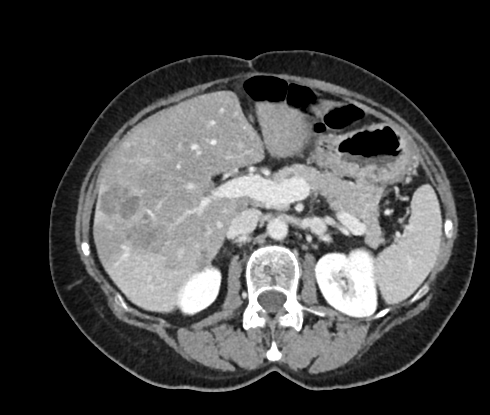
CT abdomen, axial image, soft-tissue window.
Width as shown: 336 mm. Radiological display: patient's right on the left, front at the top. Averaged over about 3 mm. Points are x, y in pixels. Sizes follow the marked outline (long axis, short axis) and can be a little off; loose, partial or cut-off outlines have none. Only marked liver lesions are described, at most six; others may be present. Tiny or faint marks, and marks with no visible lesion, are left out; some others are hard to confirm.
Description: A lobulated hypoattenuating mass is seen in the right lobe. Its attenuation is about 75 HU; the adjacent liver is about 95 HU. Its attenuation is heterogeneous, from about 50 to 115 HU. It could be a cluster of lesions or two adjacent lesions that have merged. It lies at (154, 233).
IMPRESSION: Lobulated hypoattenuating mass in the right lobe on this slice.